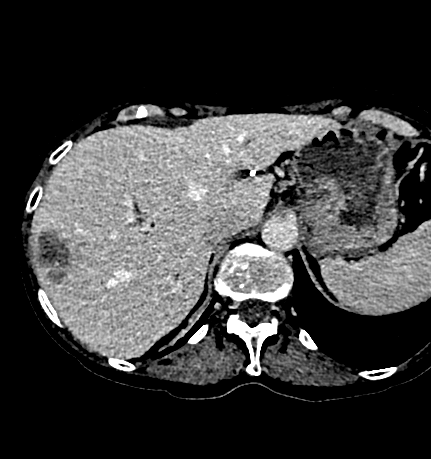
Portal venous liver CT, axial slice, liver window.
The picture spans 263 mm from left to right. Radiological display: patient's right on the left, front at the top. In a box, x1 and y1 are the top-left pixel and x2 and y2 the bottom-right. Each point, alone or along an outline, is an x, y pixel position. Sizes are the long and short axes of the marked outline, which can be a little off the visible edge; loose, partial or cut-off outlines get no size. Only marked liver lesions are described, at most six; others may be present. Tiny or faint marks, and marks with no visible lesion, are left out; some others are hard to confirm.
FINDINGS: This slice shows an ovoid hypoattenuating, poorly enhancing mass lesion in the right lobe, about 31 x 21 mm. Its attenuation is about 55 HU; the adjacent liver is about 100 HU. It lies within x1=38 y1=231 x2=71 y2=280.
Summary: Ovoid hypoattenuating, poorly enhancing mass lesion in the right lobe, 3.1 cm on this slice.